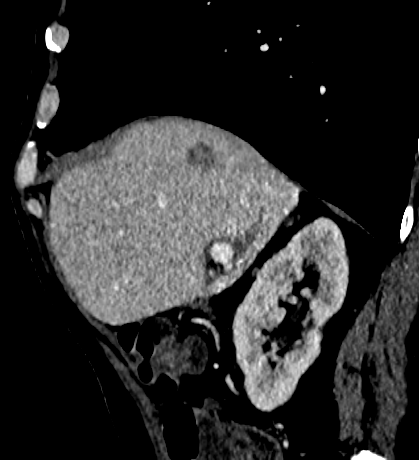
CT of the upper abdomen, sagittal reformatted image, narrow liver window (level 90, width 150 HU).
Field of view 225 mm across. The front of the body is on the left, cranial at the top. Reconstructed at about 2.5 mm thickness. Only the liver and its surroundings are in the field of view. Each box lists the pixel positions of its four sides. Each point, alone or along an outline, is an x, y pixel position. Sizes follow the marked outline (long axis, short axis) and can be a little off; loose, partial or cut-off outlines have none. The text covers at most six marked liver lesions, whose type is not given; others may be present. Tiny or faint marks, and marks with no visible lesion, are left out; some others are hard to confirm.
FINDINGS: A rounded hypoattenuating lesion is seen in the liver; it measures about 1.6 x 1.4 cm on this plane. It is hypoattenuating to the liver parenchyma by about 25 HU (70 versus 95 HU). Its edge follows (197, 142) (206, 143) (211, 147) (215, 156) (215, 163) (212, 167) (193, 167) (187, 161) (187, 153) (190, 147).
Impression: Rounded hypoattenuating lesion in the liver, 1.6 cm on this plane.